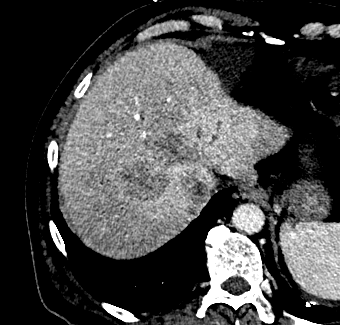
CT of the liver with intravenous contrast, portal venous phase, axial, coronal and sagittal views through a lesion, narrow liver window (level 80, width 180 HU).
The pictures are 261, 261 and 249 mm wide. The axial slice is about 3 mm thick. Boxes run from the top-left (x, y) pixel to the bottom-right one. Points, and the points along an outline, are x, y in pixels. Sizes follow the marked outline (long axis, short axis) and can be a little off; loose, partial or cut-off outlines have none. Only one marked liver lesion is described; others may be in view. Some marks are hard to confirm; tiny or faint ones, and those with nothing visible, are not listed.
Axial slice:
This slice shows a hypoattenuating mass mainly in the right lobe, about 35 by 28 mm. It measures about 75 HU against about 100 HU in the liver around it. It lies within (122, 162) to (166, 199).
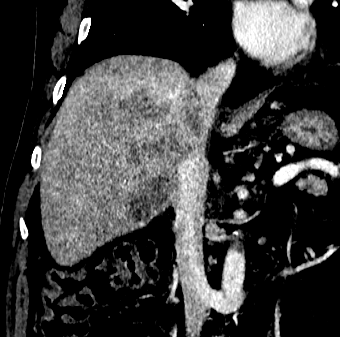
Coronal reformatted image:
38 by 28 mm. Location on the image: (119, 90) to (166, 125).
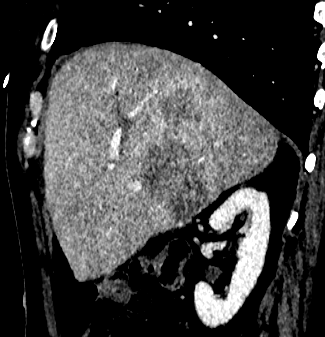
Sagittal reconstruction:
32 by 27 mm. Its bounding box is (161, 90) to (199, 123).
IMPRESSION: The lesion spans 37 mm transverse, 30 mm anteroposterior and 28 mm craniocaudal, volume about 12 mL.